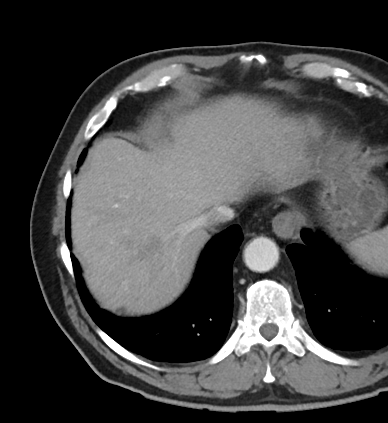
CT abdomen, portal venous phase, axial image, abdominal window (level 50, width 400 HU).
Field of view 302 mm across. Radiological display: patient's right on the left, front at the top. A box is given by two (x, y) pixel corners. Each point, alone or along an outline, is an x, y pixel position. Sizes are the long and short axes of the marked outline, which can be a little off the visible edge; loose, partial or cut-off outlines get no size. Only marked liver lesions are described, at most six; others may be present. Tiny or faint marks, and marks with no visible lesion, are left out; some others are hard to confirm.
Findings: Oval hypoattenuating lesion in the right liver lobe, about 26 x 14 mm. It is hypoattenuating to the liver parenchyma by about 20 HU (65 versus 85 HU). Outline: (152, 236) (159, 238) (161, 241) (161, 247) (159, 251) (152, 257) (147, 259) (134, 259) (133, 257) (137, 246) (142, 244).
Summary: Oval hypoattenuating lesion, 2.6 cm, in the right liver lobe.